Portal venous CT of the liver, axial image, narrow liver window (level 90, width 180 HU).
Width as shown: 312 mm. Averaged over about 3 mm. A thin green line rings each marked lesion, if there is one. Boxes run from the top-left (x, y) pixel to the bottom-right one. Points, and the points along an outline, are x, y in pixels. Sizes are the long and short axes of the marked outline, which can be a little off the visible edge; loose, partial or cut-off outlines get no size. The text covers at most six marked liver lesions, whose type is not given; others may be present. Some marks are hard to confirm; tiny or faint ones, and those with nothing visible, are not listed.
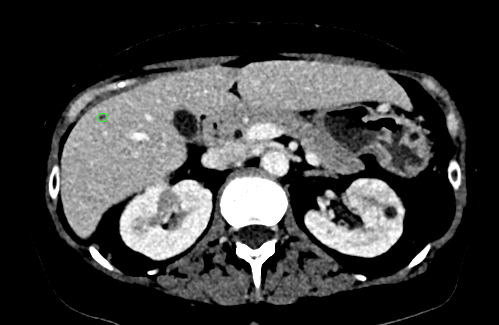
Findings: Hypoattenuating lesion in the right liver lobe, about 0.6 x 0.4 cm. It is too small to characterize.
Conclusion: Hypoattenuating lesion, 6 mm, in the right liver lobe.